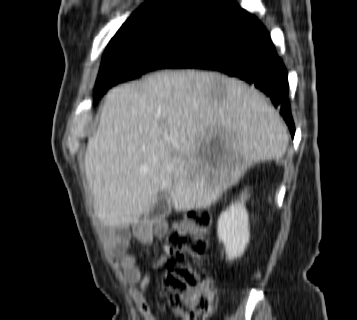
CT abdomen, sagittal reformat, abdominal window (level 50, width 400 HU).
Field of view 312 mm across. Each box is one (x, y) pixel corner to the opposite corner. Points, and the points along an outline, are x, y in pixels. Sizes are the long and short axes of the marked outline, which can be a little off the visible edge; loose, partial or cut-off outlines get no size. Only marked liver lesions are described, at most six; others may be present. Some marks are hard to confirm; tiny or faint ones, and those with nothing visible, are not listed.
On this image: This plane shows two marked liver lesions. (1) Large hypoattenuating mass lesion, in the right lobe, at (212, 157). (2) Ovoid hypoattenuating lesion in the right liver lobe, at (215, 91). Only its margin lies in this plane. Lesion 1's attenuation is about 65 HU; the adjacent liver is about 105 HU. It is heterogeneous, ranging from about 20 to 100 HU.
Summary: Multiple liver lesions in the right lobe.